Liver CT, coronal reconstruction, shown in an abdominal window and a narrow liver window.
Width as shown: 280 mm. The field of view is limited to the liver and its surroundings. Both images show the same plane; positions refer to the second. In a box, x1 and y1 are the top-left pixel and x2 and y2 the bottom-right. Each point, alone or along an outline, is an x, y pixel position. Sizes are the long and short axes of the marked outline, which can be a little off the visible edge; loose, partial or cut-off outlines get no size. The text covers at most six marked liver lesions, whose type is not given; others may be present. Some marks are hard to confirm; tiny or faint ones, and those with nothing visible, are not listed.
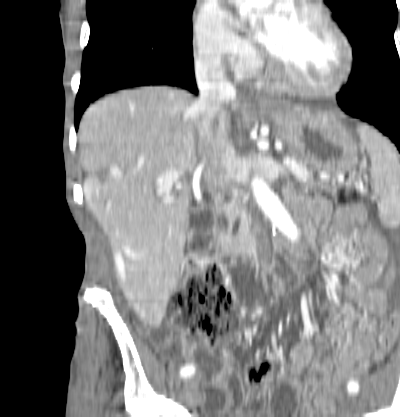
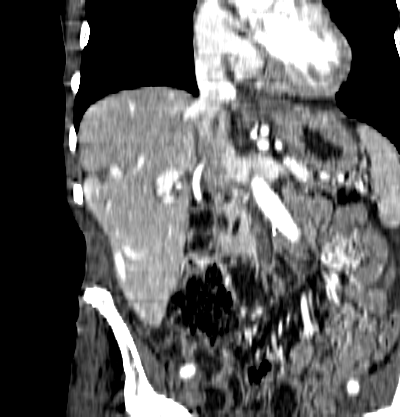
Hypoattenuating lesion in the right liver lobe, about 13 x 11 mm. Its attenuation is about 75 HU; the adjacent liver is about 120 HU. Location on the image: x1=96 y1=164 x2=110 y2=181.